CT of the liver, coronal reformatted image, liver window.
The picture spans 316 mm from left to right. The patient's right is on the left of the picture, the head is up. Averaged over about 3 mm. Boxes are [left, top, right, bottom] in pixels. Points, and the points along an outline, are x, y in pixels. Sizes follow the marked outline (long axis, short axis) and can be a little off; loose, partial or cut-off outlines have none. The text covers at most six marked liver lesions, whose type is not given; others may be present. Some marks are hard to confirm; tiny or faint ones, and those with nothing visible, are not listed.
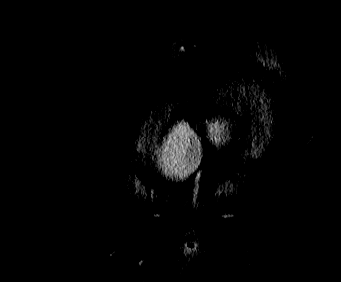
FINDINGS: A hypoattenuating focal lesion is seen in the left liver lobe, abutting the liver capsule. Its attenuation is about 45 HU; the adjacent liver is about 65 HU. Location on the image: (193, 149).
IMPRESSION: Hypoattenuating focal lesion in the left liver lobe.